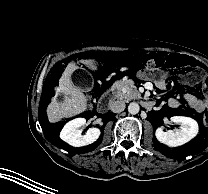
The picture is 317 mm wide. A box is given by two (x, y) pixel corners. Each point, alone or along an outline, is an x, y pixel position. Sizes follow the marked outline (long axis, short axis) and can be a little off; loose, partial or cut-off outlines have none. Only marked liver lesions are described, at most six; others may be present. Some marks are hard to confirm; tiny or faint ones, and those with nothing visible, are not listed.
CT of the liver with intravenous contrast, portal venous phase, axial slice, liver window.
Description: This slice shows a round poorly enhancing, hypoattenuating lesion in the right liver lobe, about 1.6 x 1.4 cm. It measures about 45 HU against about 95 HU in the liver around it. Its outline runs through (59, 93) (62, 93) (64, 94) (64, 99) (62, 101) (57, 101) (56, 100) (56, 97).
Summary: Round poorly enhancing, hypoattenuating lesion in the right liver lobe, up to 1.6 cm here.